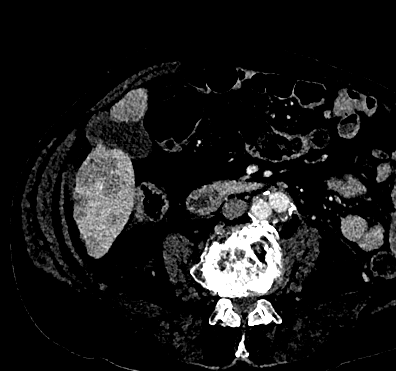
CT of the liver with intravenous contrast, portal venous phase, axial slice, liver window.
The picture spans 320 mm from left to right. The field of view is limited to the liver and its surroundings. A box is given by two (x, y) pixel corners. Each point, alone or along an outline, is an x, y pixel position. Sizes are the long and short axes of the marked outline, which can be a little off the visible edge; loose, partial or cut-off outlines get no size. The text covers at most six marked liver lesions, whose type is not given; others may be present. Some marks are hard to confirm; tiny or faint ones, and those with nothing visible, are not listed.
On this image: This slice shows five marked areas, which belong to three liver lesions. (1a) Lobulated hypoattenuating part, in the right lobe, at (101, 167). This slice passes near its lower end. (1b) Hypoattenuating part, in the liver, at (128, 109). It is larger on the slices above. (1c) Hypoattenuating part in the right lobe, abutting the liver capsule, at (93, 246). It is larger on the slices above. (2) 1.8 x 1.0 cm ovoid hypoattenuating lesion in the right liver lobe, subcapsular, within (73, 193)-(85, 214). (3) 1.0 x 0.9 cm round hypoattenuating lesion in the right lobe, within (108, 214)-(118, 225). Part 1a is hypoattenuating to the liver parenchyma by about 20 HU (75 versus 95 HU). Its outline is notched, as when neighboring lesions touch.
Conclusion: Multiple liver lesions. All are hypoattenuating to the liver.